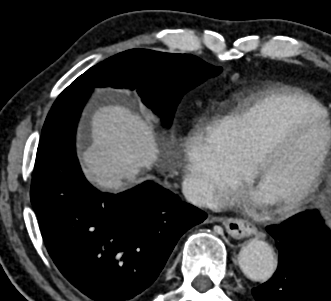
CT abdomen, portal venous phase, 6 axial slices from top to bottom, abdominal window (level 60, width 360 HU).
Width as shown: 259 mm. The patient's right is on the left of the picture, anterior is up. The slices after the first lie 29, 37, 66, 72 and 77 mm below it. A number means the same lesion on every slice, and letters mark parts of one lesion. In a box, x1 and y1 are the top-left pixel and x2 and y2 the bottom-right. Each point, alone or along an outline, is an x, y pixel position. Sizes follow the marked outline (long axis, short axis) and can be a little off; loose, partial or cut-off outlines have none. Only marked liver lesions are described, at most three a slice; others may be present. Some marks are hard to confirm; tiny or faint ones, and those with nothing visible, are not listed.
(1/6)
(1) Hypoattenuating lesion in the right liver lobe, about 6 mm. It is too small to characterize. Position: x1=121 y1=178 x2=127 y2=183.
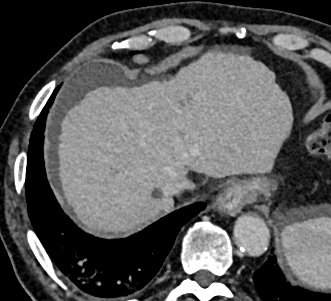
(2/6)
(2) There is a hypoattenuating focal lesion in the liver, measuring about 10 by 9 mm. It is hypoattenuating to the liver parenchyma by about 90 HU (10 versus 100 HU). It is well circumscribed. Location on the image: x1=151 y1=188 x2=162 y2=198.
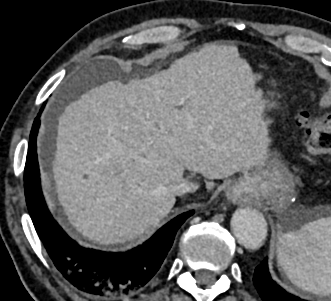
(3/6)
(3) This slice shows a hypoattenuating lesion in the right liver lobe, about 4 mm. It is too small to characterize. Position: x1=83 y1=174 x2=87 y2=178.
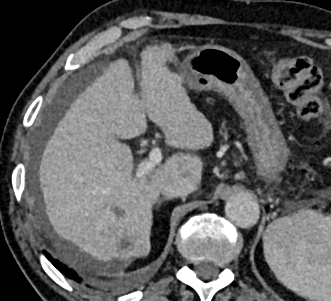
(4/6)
Two focal liver lesions are marked on this slice. (4) Hypoattenuating, poorly enhancing focal lesion in the right hepatic lobe, toward the back, at (121, 243). (5) 10 by 7 mm ovoid hypoattenuating lesion in the right liver lobe, toward the back, within x1=113 y1=207 x2=124 y2=216. Lesion 4 is hypoattenuating to the liver parenchyma by about 40 HU (50 versus 90 HU).
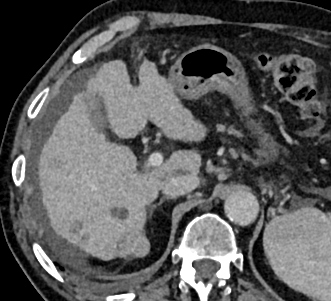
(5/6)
Five marked liver lesions are seen on this slice. (4) Hypoattenuating focal lesion in the right hepatic lobe, posteriorly, at (125, 241). (5) 15 by 10 mm oval hypoattenuating lesion in the right lobe, posteriorly, within x1=110 y1=207 x2=128 y2=219. (6) Hypoattenuating focal lesion, in the right lobe, at (55, 162). Lesion 4's attenuation is about 70 HU; the adjacent liver is about 90 HU.
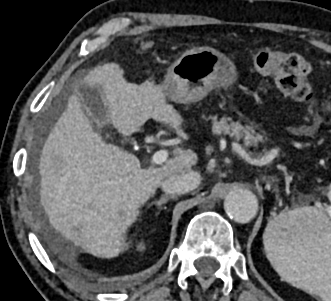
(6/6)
At least two marked liver lesions are seen on this slice. (6) Round hypoattenuating lesion, 15 by 14 mm, in the right liver lobe, within x1=49 y1=153 x2=65 y2=171. (7) Hypoattenuating lesion, 7 mm, in the right lobe, toward the back, within x1=72 y1=226 x2=80 y2=232. Lesion 6's attenuation is about 80 HU; the adjacent liver is about 100 HU.
IMPRESSION: These slices show eight marked liver lesions.